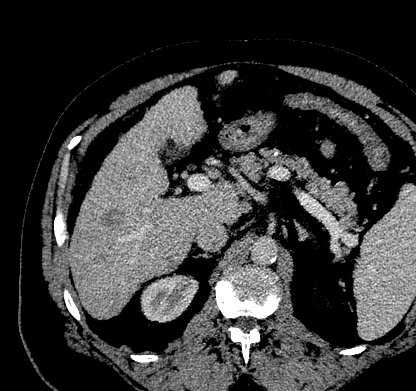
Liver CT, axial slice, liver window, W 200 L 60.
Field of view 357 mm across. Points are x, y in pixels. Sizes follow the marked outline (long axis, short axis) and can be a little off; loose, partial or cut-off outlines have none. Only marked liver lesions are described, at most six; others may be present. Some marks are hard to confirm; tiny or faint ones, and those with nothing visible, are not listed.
There is a hypoattenuating lesion in the right lobe. This slice passes near its upper end. It is hypoattenuating to the liver parenchyma by about 25 HU (50 versus 75 HU). It lies at (110, 219).